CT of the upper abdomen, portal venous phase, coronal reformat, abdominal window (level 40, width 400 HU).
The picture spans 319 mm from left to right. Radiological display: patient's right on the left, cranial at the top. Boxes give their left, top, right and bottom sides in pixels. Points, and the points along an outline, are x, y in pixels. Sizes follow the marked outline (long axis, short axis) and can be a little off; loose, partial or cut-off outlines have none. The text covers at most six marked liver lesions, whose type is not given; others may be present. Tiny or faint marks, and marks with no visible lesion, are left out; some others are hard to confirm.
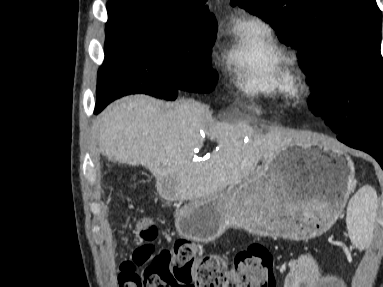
Rounded poorly enhancing, hypoattenuating lesion in the liver, about 1.9 x 1.8 cm. It is hypoattenuating to the liver parenchyma by about 35 HU (60 versus 95 HU). Its edge follows (165, 175) (174, 175) (179, 182) (178, 190) (172, 196) (166, 196) (160, 190) (159, 181) (161, 177).